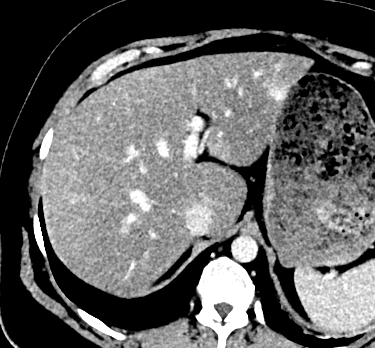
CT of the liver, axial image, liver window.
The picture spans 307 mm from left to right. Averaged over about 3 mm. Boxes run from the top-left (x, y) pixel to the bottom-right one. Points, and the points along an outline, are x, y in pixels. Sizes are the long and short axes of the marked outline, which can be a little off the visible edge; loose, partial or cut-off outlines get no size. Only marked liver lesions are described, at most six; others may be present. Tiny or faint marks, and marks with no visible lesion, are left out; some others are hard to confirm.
Description: This slice shows a hyperattenuating lesion in the left lobe. This slice passes near its lower end. It is hyperattenuating to the liver parenchyma by about 50 HU (115 versus 65 HU). It lies at (279, 93).
IMPRESSION: Hyperattenuating lesion in the left lobe.